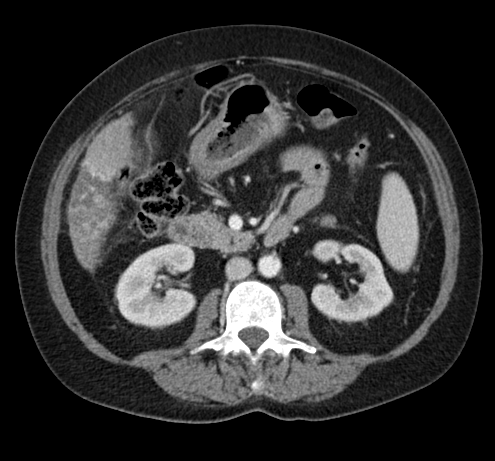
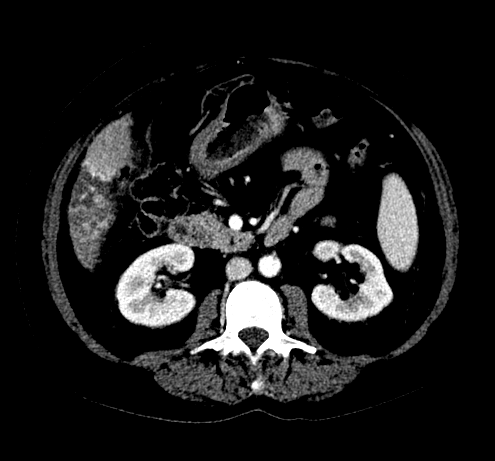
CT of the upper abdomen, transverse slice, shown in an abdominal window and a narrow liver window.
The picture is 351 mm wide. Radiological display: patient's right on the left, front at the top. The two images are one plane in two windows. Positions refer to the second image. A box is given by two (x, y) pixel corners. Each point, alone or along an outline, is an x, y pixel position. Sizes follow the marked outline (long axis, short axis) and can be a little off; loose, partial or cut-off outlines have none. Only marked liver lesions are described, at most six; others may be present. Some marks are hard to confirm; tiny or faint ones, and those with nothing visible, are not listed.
{"findings": "A lesion is seen in the right lobe, subcapsular. This slice passes near its lower end.", "appearance": "It is heterogeneous, ranging from about 25 to 95 HU.", "position": "(91, 194).", "impression": "Lesion in the right lobe."}